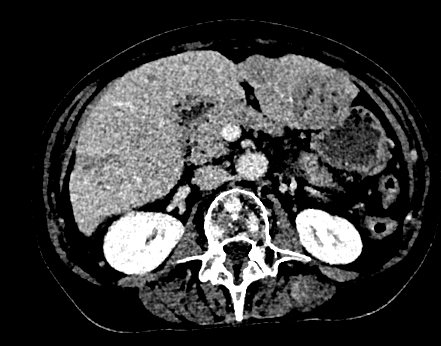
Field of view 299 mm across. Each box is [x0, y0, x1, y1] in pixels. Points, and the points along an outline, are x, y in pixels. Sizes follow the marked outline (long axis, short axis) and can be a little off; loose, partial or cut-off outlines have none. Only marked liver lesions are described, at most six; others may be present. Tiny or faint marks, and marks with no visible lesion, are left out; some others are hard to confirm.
Portal venous CT of the liver, axial slice, narrow liver window (level 80, width 150 HU).
On this image: Two focal liver lesions are marked on this slice. (1) Round slightly hypoattenuating mass, 43 x 38 mm, in the left liver lobe, outline 331,73 337,73 341,77 345,90 349,96 348,103 339,112 339,122 328,129 301,125 295,119 292,111 293,91 295,87 309,75 324,75. (2) 19 x 18 mm slightly hypoattenuating focal lesion in the left hepatic lobe, subcapsular, outline 253,57 263,58 272,66 272,73 264,82 252,81 246,73 246,63. Lesion 1's attenuation is about 75 HU; the adjacent liver is about 90 HU.
Summary: Two liver lesions in the left lobe, the largest 4.3 cm on this slice.